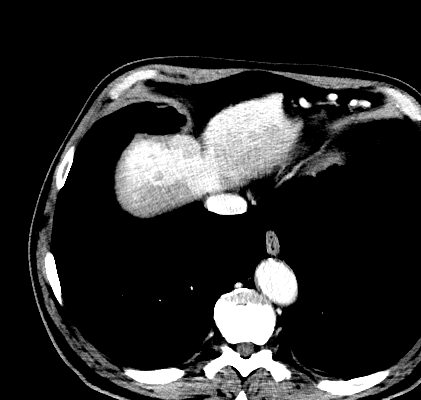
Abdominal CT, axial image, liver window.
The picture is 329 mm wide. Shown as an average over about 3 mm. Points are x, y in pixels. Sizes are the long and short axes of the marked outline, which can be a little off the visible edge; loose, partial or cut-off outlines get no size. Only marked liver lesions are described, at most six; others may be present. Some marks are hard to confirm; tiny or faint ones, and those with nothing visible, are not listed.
Findings: Focal lesion in the liver, about 9 mm. It is too small to characterize. It lies at (158, 177).
Conclusion: Focal lesion in the liver, up to 9 mm here.